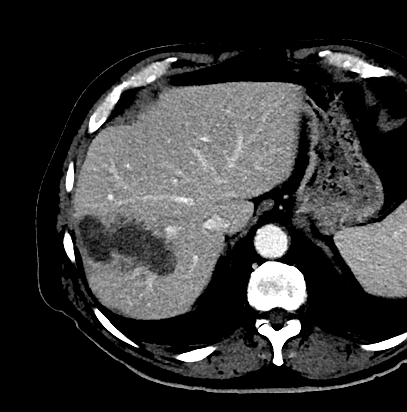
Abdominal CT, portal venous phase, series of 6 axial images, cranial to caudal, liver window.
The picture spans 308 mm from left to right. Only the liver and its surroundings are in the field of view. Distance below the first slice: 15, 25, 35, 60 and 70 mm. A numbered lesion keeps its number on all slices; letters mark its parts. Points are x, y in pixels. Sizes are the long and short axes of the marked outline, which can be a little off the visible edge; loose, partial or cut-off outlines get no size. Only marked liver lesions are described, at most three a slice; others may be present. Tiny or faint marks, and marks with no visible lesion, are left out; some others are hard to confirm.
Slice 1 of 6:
(1) This slice shows a poorly enhancing, hypoattenuating lesion in the right lobe, about 82 by 38 mm. Its attenuation is about 35 HU; the adjacent liver is about 85 HU.
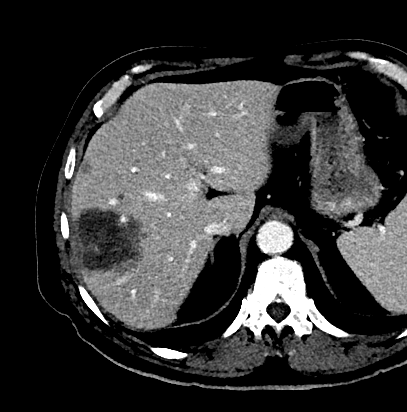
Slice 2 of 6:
(1) There is a poorly enhancing, hypoattenuating mass lesion in the right hepatic lobe, measuring about 56 by 48 mm. It is hypoattenuating to the liver parenchyma by about 50 HU (35 versus 85 HU).
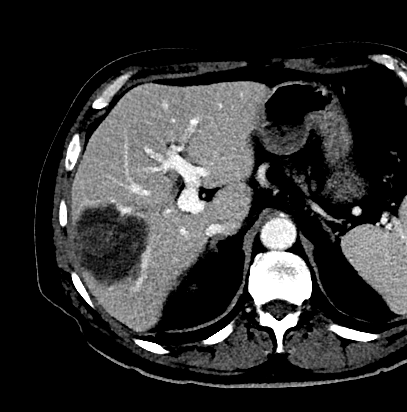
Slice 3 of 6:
(1) This slice shows a rounded hypoattenuating lesion in the right hepatic lobe, about 64 by 60 mm. Its attenuation is about 30 HU; the adjacent liver is about 90 HU.
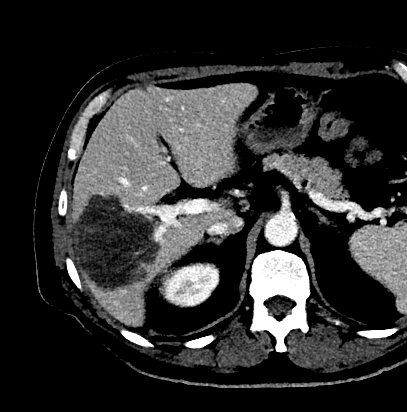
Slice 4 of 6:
(1) Hypoattenuating lesion in the right lobe, about 74 by 67 mm. It is hypoattenuating to the liver parenchyma by about 60 HU (30 versus 90 HU).
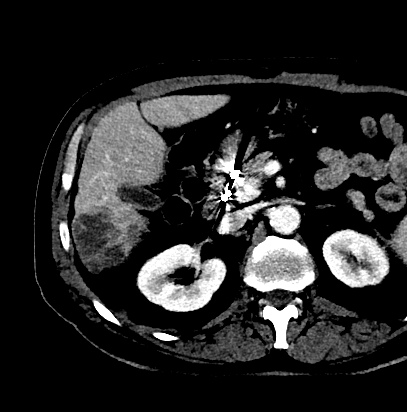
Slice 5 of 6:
(1) There is a poorly enhancing, hypoattenuating lesion in the right lobe, subcapsular, measuring about 50 by 45 mm. It is hypoattenuating to the liver parenchyma by about 45 HU (40 versus 85 HU).
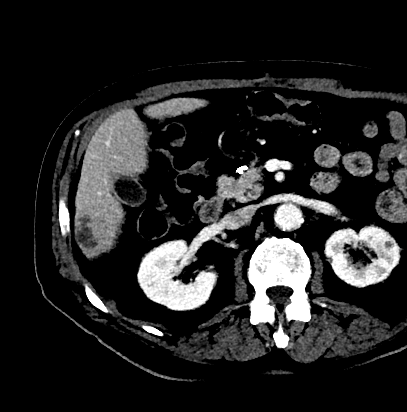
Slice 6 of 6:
(1) This slice shows an oval hypoattenuating, poorly enhancing lesion in the right hepatic lobe, subcapsular. It is larger on the slices above. Its attenuation is about 40 HU; the adjacent liver is about 85 HU. It lies at (85, 237).
IMPRESSION: One marked liver lesion is seen on these slices in the right lobe. It is 9.4 x 7.3 x 11.5 cm in extent (transverse x anteroposterior x craniocaudal), about 250 mL.